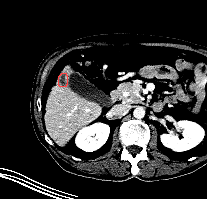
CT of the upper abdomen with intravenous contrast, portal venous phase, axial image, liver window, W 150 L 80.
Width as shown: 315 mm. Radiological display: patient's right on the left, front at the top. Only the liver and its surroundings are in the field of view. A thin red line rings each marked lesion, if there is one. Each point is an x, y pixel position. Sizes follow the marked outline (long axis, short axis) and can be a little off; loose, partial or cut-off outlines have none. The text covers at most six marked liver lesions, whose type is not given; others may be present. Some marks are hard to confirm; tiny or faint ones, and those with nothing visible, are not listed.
Description: There is an ovoid poorly enhancing, hypoattenuating focal lesion in the right hepatic lobe, measuring about 19 x 13 mm. It measures about 55 HU against about 100 HU in the liver around it.
Impression: Ovoid poorly enhancing, hypoattenuating focal lesion, 1.9 cm, in the right hepatic lobe.